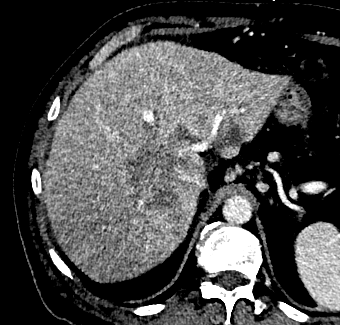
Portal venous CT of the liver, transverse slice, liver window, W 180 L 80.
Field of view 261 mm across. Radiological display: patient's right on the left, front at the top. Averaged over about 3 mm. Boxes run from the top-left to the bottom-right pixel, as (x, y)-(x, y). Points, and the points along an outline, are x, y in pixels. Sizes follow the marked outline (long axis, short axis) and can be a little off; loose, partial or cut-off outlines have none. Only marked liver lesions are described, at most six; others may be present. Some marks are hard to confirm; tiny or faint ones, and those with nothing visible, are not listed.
Findings: Large hypoattenuating lesion in the liver. It measures about 70 HU against about 95 HU in the liver around it. It enhances only in part, measuring from about 35 to 105 HU. Its outline is notched, as when neighboring lesions touch. Location on the image: (156, 169).
Summary: Large hypoattenuating lesion in the liver on this slice.